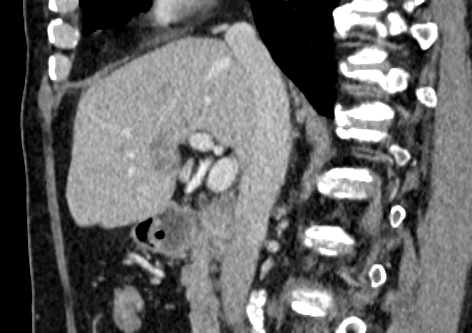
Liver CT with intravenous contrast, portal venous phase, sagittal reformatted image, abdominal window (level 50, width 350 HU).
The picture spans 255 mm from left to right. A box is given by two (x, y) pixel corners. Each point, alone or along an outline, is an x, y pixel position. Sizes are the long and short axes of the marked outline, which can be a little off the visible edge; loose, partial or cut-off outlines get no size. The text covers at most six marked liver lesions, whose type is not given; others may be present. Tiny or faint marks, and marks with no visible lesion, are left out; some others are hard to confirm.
This plane shows an oval hypoattenuating lesion in the left hepatic lobe, about 2.1 x 1.3 cm. It is hypoattenuating to the liver parenchyma by about 35 HU (65 versus 100 HU). Its outline runs through (159, 137) (168, 142) (175, 157) (176, 165) (171, 173) (163, 173) (155, 169) (152, 164) (150, 146).